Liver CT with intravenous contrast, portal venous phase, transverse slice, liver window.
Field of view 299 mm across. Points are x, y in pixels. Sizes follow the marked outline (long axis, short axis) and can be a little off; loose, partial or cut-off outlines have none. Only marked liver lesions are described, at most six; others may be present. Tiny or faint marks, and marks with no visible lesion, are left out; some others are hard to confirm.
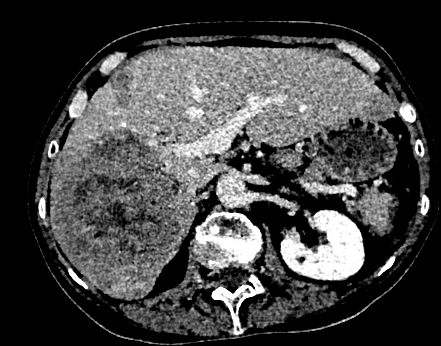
- Findings: One marked liver lesion appears as at least two separate parts on this slice. (1a) Large hypoattenuating part mainly in the right lobe, at (118, 204). (1b) Hypoattenuating part, 2.5 x 1.4 cm, in the liver, at (121, 80).
- Appearance: Part 1a is hypoattenuating to the liver parenchyma by about 25 HU (60 versus 85 HU).